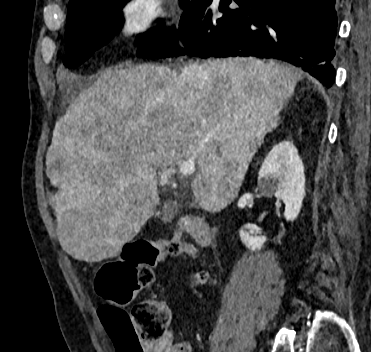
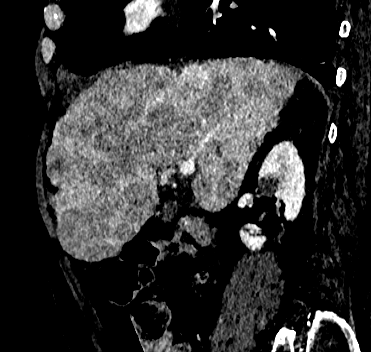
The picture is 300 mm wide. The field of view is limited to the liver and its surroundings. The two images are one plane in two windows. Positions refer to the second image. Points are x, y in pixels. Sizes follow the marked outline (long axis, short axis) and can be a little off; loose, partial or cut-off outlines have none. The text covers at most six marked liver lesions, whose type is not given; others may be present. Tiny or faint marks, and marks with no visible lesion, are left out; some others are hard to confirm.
CT of the liver with intravenous contrast, portal venous phase, sagittal reformatted image, soft-tissue window, then liver window.
Findings: One marked liver lesion appears as at least five separate parts on this plane. (1a) Large hypoattenuating part in the liver, at (89, 129). (1b) Large mildly hypoattenuating part mainly in the right lobe, at (202, 139). (1c) Large hypoattenuating part, in the liver, at (102, 240). (1d) Lobulated hypoattenuating part in the right lobe, posteriorly, at (276, 86). (1e) Hypoattenuating part in the liver, at (149, 83). Part 1a measures about 70 HU against about 90 HU in the liver around it. It could be a cluster of lesions or two adjacent lesions that have merged.